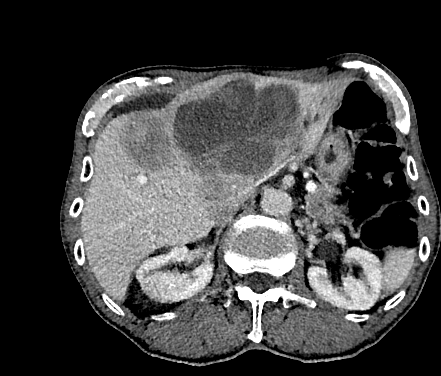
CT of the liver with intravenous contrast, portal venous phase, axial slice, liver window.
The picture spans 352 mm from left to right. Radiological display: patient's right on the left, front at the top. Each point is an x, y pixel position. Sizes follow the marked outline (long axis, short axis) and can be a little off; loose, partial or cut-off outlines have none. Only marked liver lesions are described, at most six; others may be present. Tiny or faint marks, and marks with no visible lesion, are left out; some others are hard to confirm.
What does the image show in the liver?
This slice shows a lobulated hypoattenuating, poorly enhancing mass lesion in the liver, about 14.6 x 8.6 cm overall.
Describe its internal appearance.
It measures about 45 HU against about 90 HU in the liver around it. It could be a cluster of lesions or two adjacent lesions that have merged.